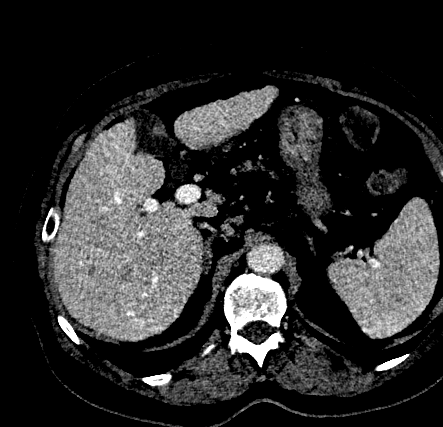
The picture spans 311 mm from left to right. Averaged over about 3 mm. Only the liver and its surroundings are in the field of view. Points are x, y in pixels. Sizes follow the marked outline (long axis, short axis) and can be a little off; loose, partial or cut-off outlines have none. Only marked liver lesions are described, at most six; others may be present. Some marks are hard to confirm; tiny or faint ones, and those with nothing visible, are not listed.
Portal venous CT of the liver, transverse slice, liver window, W 180 L 100.
Two focal liver lesions are marked on this slice. (1) 1.0 x 0.7 cm ovoid hypoattenuating lesion in the right liver lobe, posteriorly, at (126, 271). (2) Hypoattenuating lesion, in the right liver lobe, posteriorly, at (91, 270). Lesion 1 measures about 85 HU against about 115 HU in the liver around it.